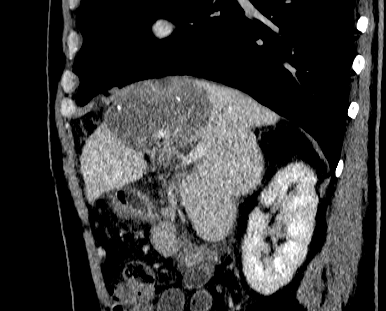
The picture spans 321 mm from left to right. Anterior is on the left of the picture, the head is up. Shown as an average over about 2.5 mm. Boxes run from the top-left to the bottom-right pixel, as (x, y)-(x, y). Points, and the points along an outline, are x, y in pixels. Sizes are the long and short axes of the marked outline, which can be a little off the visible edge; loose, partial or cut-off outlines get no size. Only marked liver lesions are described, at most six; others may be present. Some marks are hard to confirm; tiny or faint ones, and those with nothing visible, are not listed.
Liver CT, sagittal reformatted image, liver window.
On this image: A large hypoattenuating mass is seen in the liver. Its attenuation is about 45 HU; the adjacent liver is about 80 HU. It could be a cluster of lesions or two adjacent lesions that have merged. Position: (181, 104).
Impression: Large hypoattenuating mass in the liver on this plane.